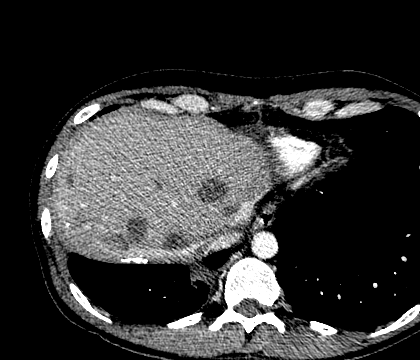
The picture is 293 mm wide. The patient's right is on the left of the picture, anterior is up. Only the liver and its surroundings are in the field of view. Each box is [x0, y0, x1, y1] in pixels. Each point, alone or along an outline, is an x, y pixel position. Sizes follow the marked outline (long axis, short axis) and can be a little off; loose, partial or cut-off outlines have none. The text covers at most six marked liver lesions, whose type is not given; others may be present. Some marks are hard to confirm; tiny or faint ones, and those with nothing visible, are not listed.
Abdominal CT, axial slice, liver window, W 200 L 70.
FINDINGS: Five focal liver lesions are marked on this slice. (1) Lobulated hypoattenuating lesion, 33 by 20 mm overall, in the liver, outline 209,179 218,179 224,182 227,186 228,193 224,201 234,202 238,205 238,210 232,218 227,218 222,214 221,211 224,204 223,202 207,202 200,197 199,189 202,183. (2) Lobulated hypoattenuating lesion, 32 by 17 mm overall, in the right lobe, toward the back, outline 134,217 141,217 146,221 146,235 141,240 130,241 125,249 113,246 105,240 115,235 124,236 126,234 128,221. (3) 19 by 13 mm oval hypoattenuating lesion in the right liver lobe, posteriorly, outline 172,232 181,232 187,237 189,241 188,244 175,250 164,248 163,240 168,234. (4) Hypoattenuating focal lesion, 7 by 5 mm, in the right liver lobe, within [67, 175, 73, 184]. (5) Hypoattenuating lesion, in the right liver lobe, at (158, 185). Lesion 1 is hypoattenuating to the liver parenchyma by about 45 HU (40 versus 85 HU). It could be a cluster of lesions or two adjacent lesions that have merged.
Conclusion: Multiple liver lesions, up to 3.3 cm here. All are hypoattenuating to the liver.